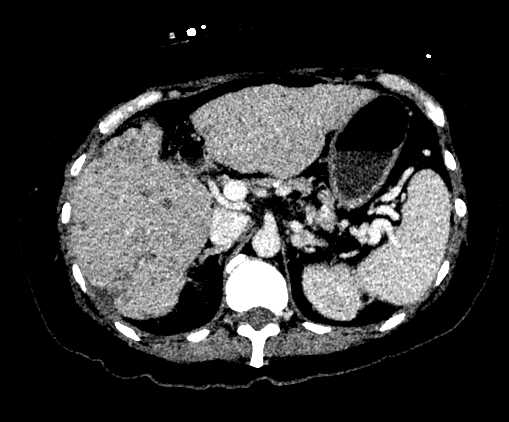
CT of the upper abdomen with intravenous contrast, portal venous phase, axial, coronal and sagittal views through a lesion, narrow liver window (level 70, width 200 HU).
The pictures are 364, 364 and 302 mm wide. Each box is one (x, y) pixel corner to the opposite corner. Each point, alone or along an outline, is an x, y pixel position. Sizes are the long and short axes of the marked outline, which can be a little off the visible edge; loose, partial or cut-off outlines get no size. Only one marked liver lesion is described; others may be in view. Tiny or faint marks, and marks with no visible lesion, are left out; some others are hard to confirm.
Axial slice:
Hypoattenuating focal lesion in the right liver lobe. It is hypoattenuating to the liver parenchyma by about 30 HU (65 versus 95 HU). Position: (141, 260).
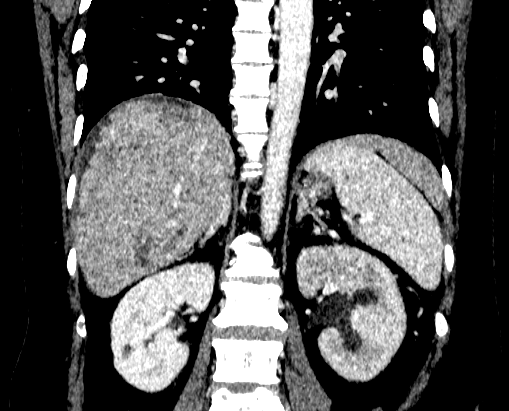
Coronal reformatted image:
Position: (143, 244).
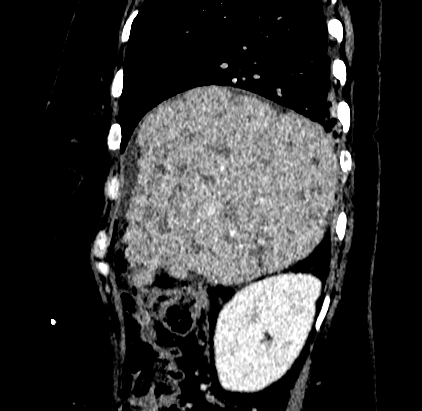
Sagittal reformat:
It lies at (260, 246).
Impression: Hypoattenuating focal lesion in the right liver lobe.